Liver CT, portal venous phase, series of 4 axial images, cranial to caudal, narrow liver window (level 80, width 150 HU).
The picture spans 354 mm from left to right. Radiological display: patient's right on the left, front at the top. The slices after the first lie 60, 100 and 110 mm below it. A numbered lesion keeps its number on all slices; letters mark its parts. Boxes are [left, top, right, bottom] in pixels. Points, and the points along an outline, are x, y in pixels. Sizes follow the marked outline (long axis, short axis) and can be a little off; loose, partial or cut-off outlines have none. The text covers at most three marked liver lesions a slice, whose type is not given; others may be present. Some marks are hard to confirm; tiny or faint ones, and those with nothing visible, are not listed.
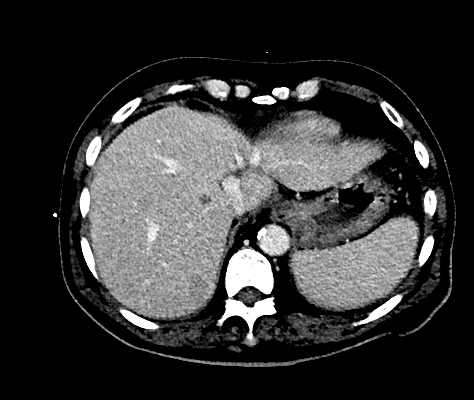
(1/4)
(1) A hypoattenuating lesion is seen in the liver; it measures about 0.9 cm on this slice. It is too small to characterize. Location on the image: [199, 194, 210, 204].
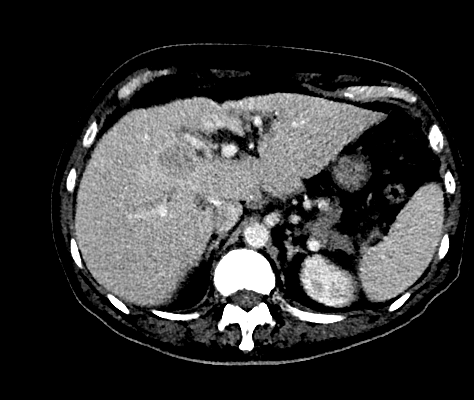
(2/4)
Two focal liver lesions are marked on this slice. (2) 2.8 x 2.2 cm slightly hypoattenuating focal lesion in the liver, within [159, 145, 194, 174]. (3) 1.2 x 1.0 cm round hypoattenuating lesion in the liver, within [196, 196, 209, 209]. Lesion 2 is hypoattenuating to the liver parenchyma by about 15 HU (90 versus 105 HU).
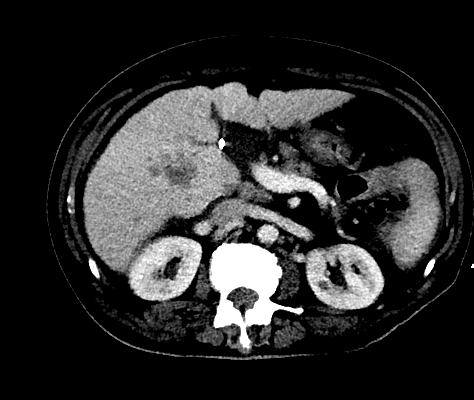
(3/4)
(4) This slice shows a hypoattenuating mass lesion in the liver, about 3.6 x 2.5 cm. It measures about 70 HU against about 100 HU in the liver around it. Position: [149, 154, 196, 188].
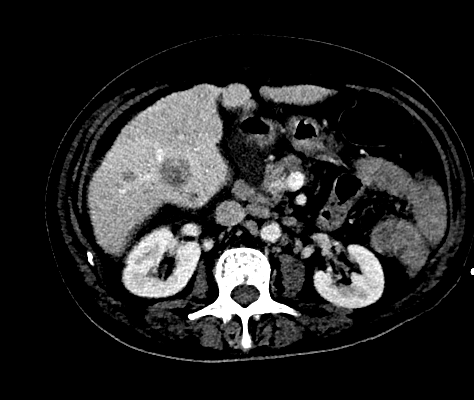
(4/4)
Two marked liver lesions are seen on this slice. (4) 2.4 x 2.3 cm rounded hypoattenuating lesion in the liver, within [160, 159, 191, 188]. (5) Hypoattenuating lesion, 1.0 x 0.8 cm, in the right hepatic lobe, within [122, 171, 135, 181]. Lesion 4 is hypoattenuating to the liver parenchyma by about 35 HU (75 versus 110 HU).
Summary: Five marked liver lesions are seen on these slices. The largest spans 36 mm transverse, 26 mm anteroposterior and 30 mm craniocaudal, volume about 12 mL.